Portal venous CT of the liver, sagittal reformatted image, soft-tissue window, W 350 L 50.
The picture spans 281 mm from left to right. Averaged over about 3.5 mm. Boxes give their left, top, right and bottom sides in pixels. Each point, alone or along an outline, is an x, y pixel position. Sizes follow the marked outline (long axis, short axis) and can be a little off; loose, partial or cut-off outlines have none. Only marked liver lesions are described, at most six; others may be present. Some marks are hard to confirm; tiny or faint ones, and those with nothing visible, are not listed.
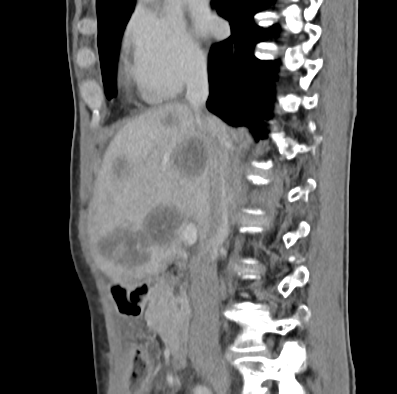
{"findings": "Four focal liver lesions are marked on this plane. (1) Poorly enhancing, hypoattenuating mass in the liver, 65 by 32 mm overall, outline (157, 206) (174, 206) (181, 213) (183, 219) (177, 233) (176, 242) (169, 246) (151, 244) (148, 248) (149, 259) (142, 266) (135, 268) (118, 266) (112, 261) (104, 259) (99, 254) (98, 241) (100, 238) (119, 226) (141, 228) (147, 214). (2) 32 by 26 mm poorly enhancing, hypoattenuating mass lesion in the liver, outline (192, 135) (201, 137) (207, 142) (209, 154) (203, 171) (196, 177) (186, 178) (182, 177) (173, 167) (171, 154) (178, 142) (183, 138) (191, 137). (3) Hypoattenuating, poorly enhancing lesion, 17 by 15 mm, in the left liver lobe, outline (121, 155) (123, 155) (129, 162) (131, 166) (131, 174) (129, 177) (116, 178) (112, 170) (112, 166) (114, 159) (120, 157). (4) Poorly enhancing, hypoattenuating lesion in the liver, at (168, 121). This plane passes near its edge.", "appearance": "Lesion 1's attenuation is about 40 HU; the adjacent liver is about 90 HU. It could be a cluster of lesions or two adjacent lesions that have merged.", "impression": "Four liver lesions, the largest 6.5 cm on this plane. All are hypoattenuating to the liver."}